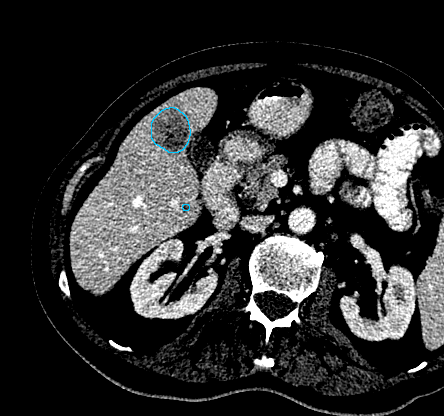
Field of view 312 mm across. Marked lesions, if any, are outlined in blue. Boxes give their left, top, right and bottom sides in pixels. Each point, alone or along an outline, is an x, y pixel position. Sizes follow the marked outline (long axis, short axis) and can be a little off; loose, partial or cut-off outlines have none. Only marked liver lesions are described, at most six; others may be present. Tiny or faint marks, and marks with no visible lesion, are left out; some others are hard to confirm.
Portal venous liver CT, axial image, narrow liver window (level 100, width 160 HU).
{"findings": "This slice shows two marked liver lesions. (1) 3.1 x 2.7 cm round hypoattenuating lesion in the liver, at (170, 129). (2) Hypoattenuating focal lesion, 0.4 cm, in the right lobe, at (186, 207). Lesion 2 is too small to characterize.", "appearance": "Lesion 1 is hypoattenuating to the liver parenchyma by about 40 HU (75 versus 115 HU).", "impression": "Multiple liver lesions, up to 3.1 cm here."}